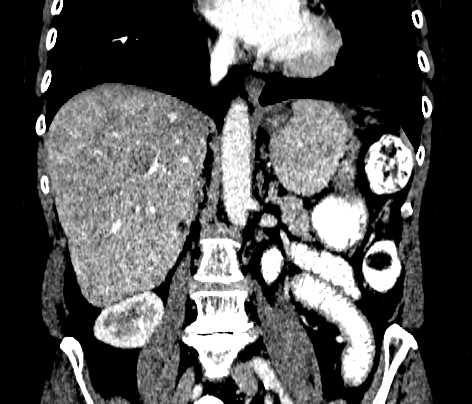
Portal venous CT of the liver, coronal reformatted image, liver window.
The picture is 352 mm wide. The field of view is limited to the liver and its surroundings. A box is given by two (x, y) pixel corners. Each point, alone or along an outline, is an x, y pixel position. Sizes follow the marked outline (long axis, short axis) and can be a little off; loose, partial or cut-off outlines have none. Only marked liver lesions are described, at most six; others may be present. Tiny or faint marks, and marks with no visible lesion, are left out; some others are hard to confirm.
Two marked liver lesions are seen on this plane. (1) 23 x 19 mm mildly hypoattenuating lesion in the right lobe, outline (135, 147) (149, 147) (154, 151) (153, 162) (144, 174) (135, 174) (130, 168) (129, 153). (2) 7 mm hypoattenuating lesion in the liver, outline (182, 221) (183, 223) (185, 223) (185, 228) (183, 230) (180, 230) (179, 223) (181, 223). Lesion 1 is hypoattenuating to the liver parenchyma by about 15 HU (75 versus 90 HU).